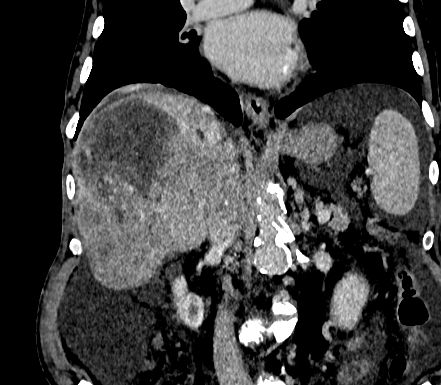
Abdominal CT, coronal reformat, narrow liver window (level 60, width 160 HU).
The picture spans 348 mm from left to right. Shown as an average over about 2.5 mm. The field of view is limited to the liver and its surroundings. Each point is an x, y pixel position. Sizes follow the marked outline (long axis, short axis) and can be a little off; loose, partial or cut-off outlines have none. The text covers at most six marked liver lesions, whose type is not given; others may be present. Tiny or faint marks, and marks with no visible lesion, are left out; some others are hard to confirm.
Findings: This plane shows at least two marked liver lesions. (1) Large hypoattenuating mass lesion, in the right hepatic lobe, at (124, 149). (2) Hypoattenuating lesion in the liver, at (200, 134). This plane passes near its edge. Lesion 1 is hypoattenuating to the liver parenchyma by about 25 HU (35 versus 60 HU). It may consist of adjoining lesions.
Impression: Multiple liver lesions.